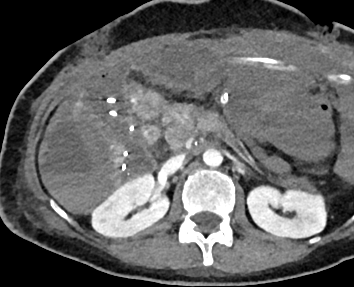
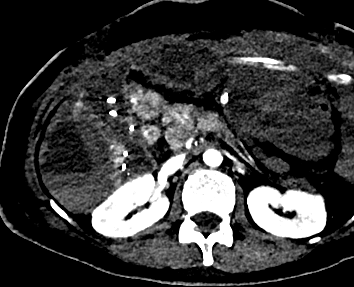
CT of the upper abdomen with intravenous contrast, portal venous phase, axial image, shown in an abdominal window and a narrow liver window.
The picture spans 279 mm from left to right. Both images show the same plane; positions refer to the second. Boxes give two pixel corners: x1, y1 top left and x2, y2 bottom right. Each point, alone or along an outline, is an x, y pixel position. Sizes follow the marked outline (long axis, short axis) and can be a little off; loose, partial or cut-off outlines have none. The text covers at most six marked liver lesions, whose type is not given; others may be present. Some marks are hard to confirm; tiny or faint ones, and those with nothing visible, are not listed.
On this image: This slice shows an oval mass lesion in the right liver lobe, subcapsular, about 91 by 66 mm. It is partially enhancing, ranging from about 20 to 80 HU. It lies within x1=39 y1=101 x2=121 y2=214.
IMPRESSION: Oval mass lesion in the right liver lobe, 9.1 cm on this slice.